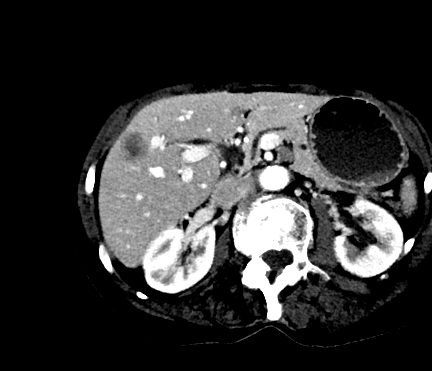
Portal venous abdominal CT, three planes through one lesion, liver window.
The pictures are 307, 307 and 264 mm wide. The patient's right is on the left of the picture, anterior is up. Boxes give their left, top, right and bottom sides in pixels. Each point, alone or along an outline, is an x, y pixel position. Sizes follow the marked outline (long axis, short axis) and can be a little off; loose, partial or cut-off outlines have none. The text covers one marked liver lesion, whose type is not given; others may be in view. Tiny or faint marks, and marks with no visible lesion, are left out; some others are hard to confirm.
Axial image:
This slice shows a round hypoattenuating lesion in the right hepatic lobe, about 21 by 20 mm. It measures about 80 HU against about 125 HU in the liver around it. Its edge follows (130, 133) (139, 134) (147, 144) (146, 154) (136, 160) (127, 160) (124, 157) (121, 148) (121, 142) (123, 138).
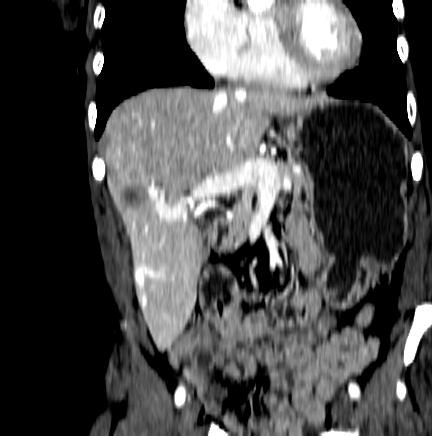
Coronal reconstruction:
It lies at (134, 196).
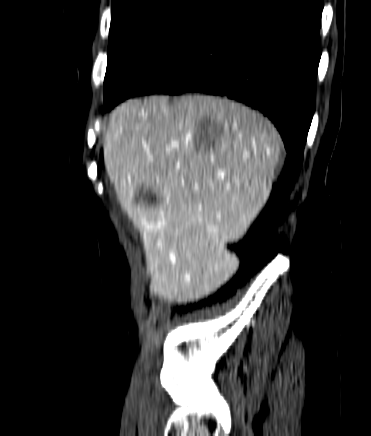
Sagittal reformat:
Position: (146, 196).
Impression: Round hypoattenuating lesion in the right hepatic lobe.